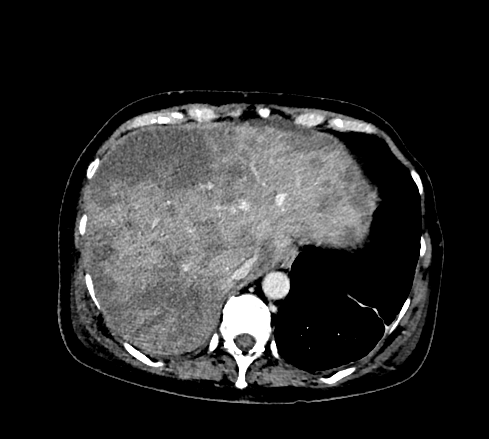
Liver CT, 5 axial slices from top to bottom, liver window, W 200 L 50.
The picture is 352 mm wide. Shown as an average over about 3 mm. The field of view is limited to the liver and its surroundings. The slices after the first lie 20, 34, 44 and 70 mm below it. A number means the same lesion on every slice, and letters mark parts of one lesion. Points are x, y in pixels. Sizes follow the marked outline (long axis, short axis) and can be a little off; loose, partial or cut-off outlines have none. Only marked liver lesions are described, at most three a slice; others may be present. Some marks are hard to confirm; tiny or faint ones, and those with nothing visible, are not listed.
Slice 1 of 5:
There are at least five marked areas on this slice; they are parts of at least three liver lesions. (1a) Large hypoattenuating part mostly in the right hepatic lobe, at (164, 313). (1b) Large hypoattenuating part, in the liver, at (176, 159). (1c) Large mildly hypoattenuating part in the liver, at (210, 242). Part 1a measures about 40 HU against about 60 HU in the liver around it. It may consist of adjoining lesions.
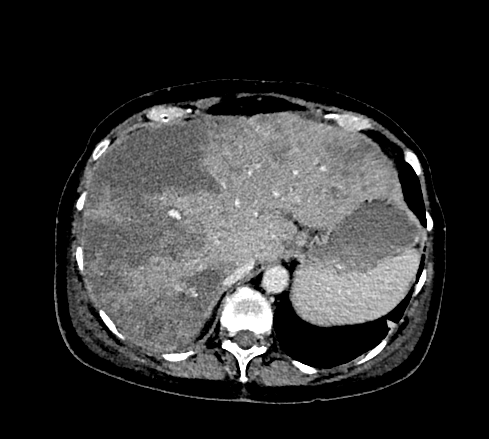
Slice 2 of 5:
There are four marked areas on this slice; they are parts of three liver lesions. (1a) Hypoattenuating part in the liver, 140 x 98 mm overall, at (148, 162). (2) Faintly hypoattenuating mass lesion, in the left lobe, at (350, 162). (1b) Large hypoattenuating part in the liver, at (197, 293). Part 1a's attenuation is about 35 HU; the adjacent liver is about 60 HU. It may consist of adjoining lesions.
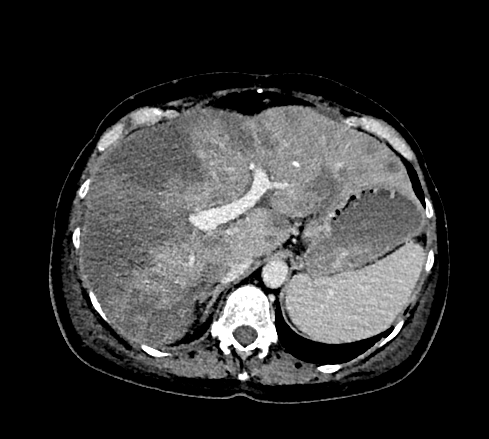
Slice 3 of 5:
This slice shows at least six marked areas, which belong to at least five liver lesions. (1a) Large hypoattenuating part, mostly in the right hepatic lobe, at (116, 245). (2) Hypoattenuating mass in the left lobe, at (327, 189). (3) Lobulated hypoattenuating lesion, 44 x 16 mm overall, in the left liver lobe, at (240, 137). Part 1a is hypoattenuating to the liver parenchyma by about 30 HU (30 versus 60 HU). It could be a cluster of lesions or two adjacent lesions that have merged.
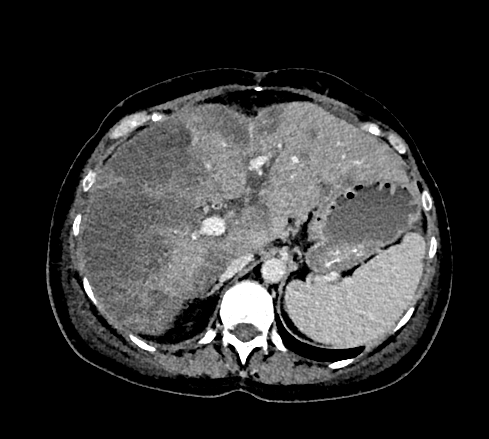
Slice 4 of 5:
This slice shows at least five marked areas, which belong to at least four liver lesions. (1) Lobulated hypoattenuating lesion, 146 x 70 mm overall, mostly in the right hepatic lobe, at (149, 180). (3a) Hypoattenuating part, in the left lobe, at (271, 120). (3b) Hypoattenuating part, in the left liver lobe, at (228, 125). Lesion 1's attenuation is about 30 HU; the adjacent liver is about 50 HU. It could be a cluster of lesions or two adjacent lesions that have merged.
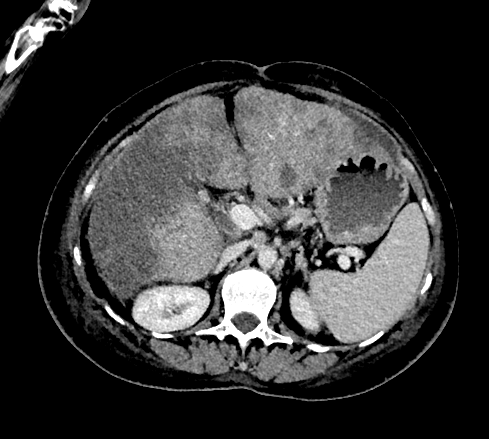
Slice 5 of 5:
At least five marked liver lesions are seen on this slice. (1) 122 x 56 mm hypoattenuating lesion mainly in the right lobe, subcapsular, at (144, 183). (4) Hypoattenuating lesion in the left liver lobe, at (364, 138). (5) 17 x 12 mm oval hypoattenuating lesion in the left lobe, at (288, 177). Lesion 1 is hypoattenuating to the liver parenchyma by about 30 HU (25 versus 55 HU).
Summary: More than 15 liver lesions are marked in the scan in both lobes.